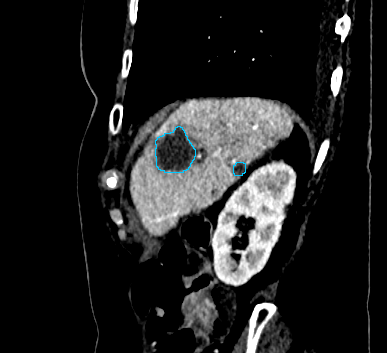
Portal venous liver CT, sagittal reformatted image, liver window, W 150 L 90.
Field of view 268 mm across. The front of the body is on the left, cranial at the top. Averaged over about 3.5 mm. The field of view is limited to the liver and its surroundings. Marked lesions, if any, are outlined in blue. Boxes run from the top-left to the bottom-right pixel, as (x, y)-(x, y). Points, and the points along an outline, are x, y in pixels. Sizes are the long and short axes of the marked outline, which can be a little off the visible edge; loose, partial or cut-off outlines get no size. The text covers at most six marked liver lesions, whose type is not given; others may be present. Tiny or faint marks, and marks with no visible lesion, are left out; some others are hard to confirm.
Description: This plane shows two marked liver lesions. (1) 3.2 x 2.8 cm round hypoattenuating, poorly enhancing lesion in the right hepatic lobe, at (174, 153). (2) Hypoattenuating lesion, 1.0 x 0.8 cm, in the right lobe, subcapsular, at (240, 167). Lesion 1 measures about 40 HU against about 105 HU in the liver around it.
Conclusion: Multiple liver lesions in the right lobe, up to 3.2 cm here.